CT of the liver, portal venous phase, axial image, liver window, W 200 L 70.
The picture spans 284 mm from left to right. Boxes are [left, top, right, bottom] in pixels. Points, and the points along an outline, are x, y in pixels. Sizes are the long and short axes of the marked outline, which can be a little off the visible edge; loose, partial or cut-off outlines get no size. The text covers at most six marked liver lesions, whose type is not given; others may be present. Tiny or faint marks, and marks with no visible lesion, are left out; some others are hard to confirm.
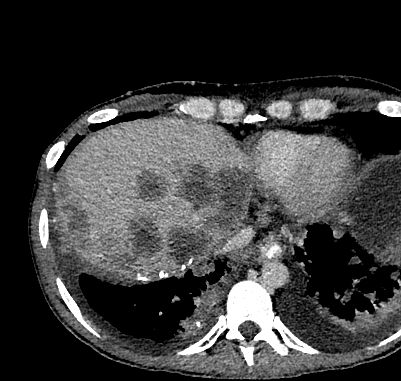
- Findings: There are at least three marked areas on this slice; they are parts of at least two liver lesions. (1a) Large hypoattenuating, poorly enhancing part, in the liver, at (222, 197). (1b) Rounded hypoattenuating, poorly enhancing part, 23 by 22 mm, mostly in the right hepatic lobe, outline 146,170 161,176 166,182 163,195 157,199 146,200 140,198 138,195 137,178 143,171. (2) Ovoid hypoattenuating lesion in the right hepatic lobe, at (77, 220). It is larger on the slices below.
- Appearance: Part 1a's attenuation is about 40 HU; the adjacent liver is about 80 HU. It may consist of adjoining lesions.
- Impression: Multiple liver lesions in both lobes. All are hypoattenuating to the liver.